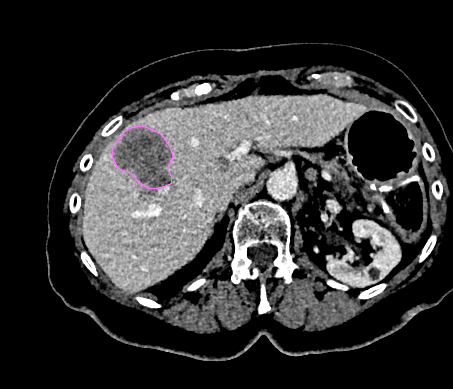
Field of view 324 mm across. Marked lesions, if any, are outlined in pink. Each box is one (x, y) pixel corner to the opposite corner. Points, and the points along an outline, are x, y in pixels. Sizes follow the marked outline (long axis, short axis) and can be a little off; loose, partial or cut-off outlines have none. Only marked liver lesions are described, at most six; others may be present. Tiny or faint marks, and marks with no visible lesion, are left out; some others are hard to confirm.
CT of the liver, portal venous phase, transverse slice, liver window, W 200 L 80.
Findings: An oval hypoattenuating lesion is seen in the right lobe; it measures about 4.9 x 3.7 cm on this slice. Its attenuation is about 60 HU; the adjacent liver is about 110 HU.
IMPRESSION: Oval hypoattenuating lesion in the right lobe, 4.9 cm on this slice.